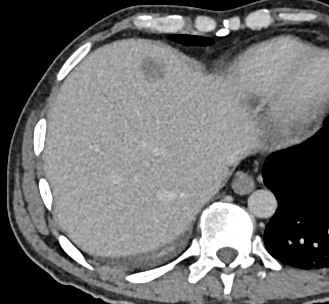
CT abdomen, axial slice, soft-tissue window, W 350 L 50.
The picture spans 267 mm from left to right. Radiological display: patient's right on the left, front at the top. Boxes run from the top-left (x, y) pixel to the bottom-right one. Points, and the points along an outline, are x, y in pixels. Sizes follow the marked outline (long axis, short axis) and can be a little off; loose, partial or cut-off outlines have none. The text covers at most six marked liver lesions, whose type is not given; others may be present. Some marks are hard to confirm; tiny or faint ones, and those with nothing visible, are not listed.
There is a hypoattenuating focal lesion in the liver, measuring about 2.3 x 1.8 cm. It measures about 55 HU against about 95 HU in the liver around it. Position: (140, 58) to (164, 80).